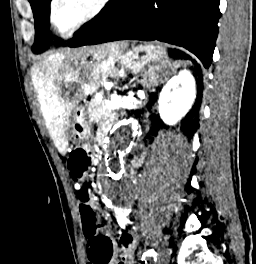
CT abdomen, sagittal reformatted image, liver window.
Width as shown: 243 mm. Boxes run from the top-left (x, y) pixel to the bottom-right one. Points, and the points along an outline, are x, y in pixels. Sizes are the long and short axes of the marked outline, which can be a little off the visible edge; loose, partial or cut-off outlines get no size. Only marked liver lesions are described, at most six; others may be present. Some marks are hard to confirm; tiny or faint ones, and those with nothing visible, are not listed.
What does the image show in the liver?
This plane shows a mass in the left liver lobe.
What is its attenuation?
It is heterogeneous, ranging from about 45 to 110 HU.
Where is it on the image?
It lies at (74, 74).